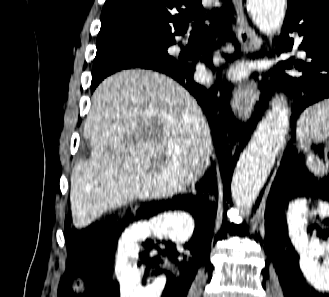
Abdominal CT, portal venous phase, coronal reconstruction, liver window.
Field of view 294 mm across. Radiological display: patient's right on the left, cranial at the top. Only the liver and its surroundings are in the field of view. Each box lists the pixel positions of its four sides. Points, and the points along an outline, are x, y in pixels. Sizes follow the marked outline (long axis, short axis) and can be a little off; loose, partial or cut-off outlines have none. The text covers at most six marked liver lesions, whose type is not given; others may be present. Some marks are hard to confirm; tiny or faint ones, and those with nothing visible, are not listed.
On this image: This plane shows three marked areas, which belong to two liver lesions. (1a) Hypoattenuating part in the right liver lobe, at (147, 133). This plane passes near its edge. (1b) Hypoattenuating part in the right hepatic lobe, at (156, 163). This plane passes near its edge. (2) Poorly enhancing, hypoattenuating lesion, 20 by 14 mm, in the right liver lobe, within left=76, top=139, right=90, bottom=160. Part 1a measures about 70 HU against about 95 HU in the liver around it.
Conclusion: Multiple liver lesions in the right lobe. All are hypoattenuating to the liver.